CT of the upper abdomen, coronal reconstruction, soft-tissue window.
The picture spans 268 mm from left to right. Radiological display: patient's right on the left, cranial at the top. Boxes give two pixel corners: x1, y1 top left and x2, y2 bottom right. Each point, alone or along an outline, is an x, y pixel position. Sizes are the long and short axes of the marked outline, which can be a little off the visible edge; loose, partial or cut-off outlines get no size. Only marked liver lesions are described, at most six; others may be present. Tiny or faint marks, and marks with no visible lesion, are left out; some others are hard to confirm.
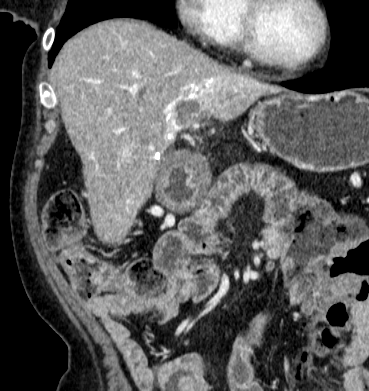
On this image: This plane shows a hypoattenuating lesion in the liver, about 17 x 14 mm. Position: x1=177 y1=100 x2=197 y2=119.
Summary: Hypoattenuating lesion in the liver, up to 1.7 cm here.